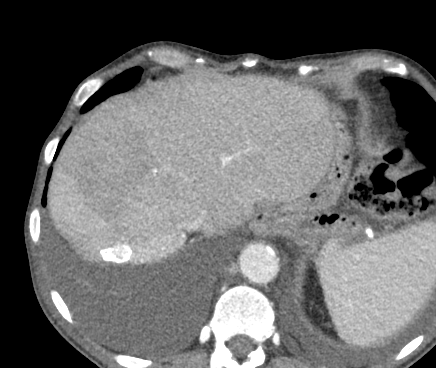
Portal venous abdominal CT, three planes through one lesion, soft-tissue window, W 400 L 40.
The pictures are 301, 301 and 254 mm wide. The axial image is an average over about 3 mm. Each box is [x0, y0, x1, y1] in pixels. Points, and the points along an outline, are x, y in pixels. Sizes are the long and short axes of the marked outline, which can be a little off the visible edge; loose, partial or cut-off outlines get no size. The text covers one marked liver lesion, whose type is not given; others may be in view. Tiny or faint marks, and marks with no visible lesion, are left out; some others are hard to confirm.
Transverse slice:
A hyperattenuating lesion is seen in the right liver lobe; it measures about 17 x 8 mm on this slice. Its attenuation is about 215 HU; the adjacent liver is about 100 HU. It contains markedly hyperattenuating material (over 500 HU) at (108, 255). Location on the image: [104, 247, 127, 260].
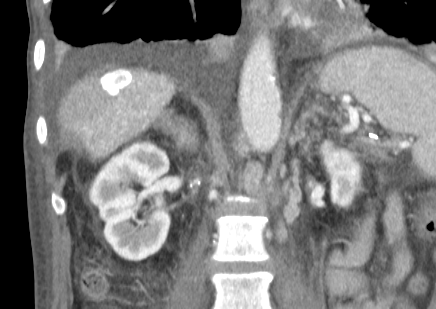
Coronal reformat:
Location on the image: (111, 81).
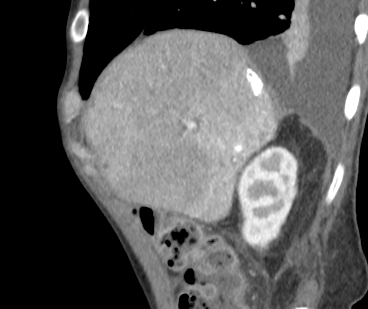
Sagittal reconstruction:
Position: (255, 81).
Summary: Hyperattenuating lesion in the right liver lobe.